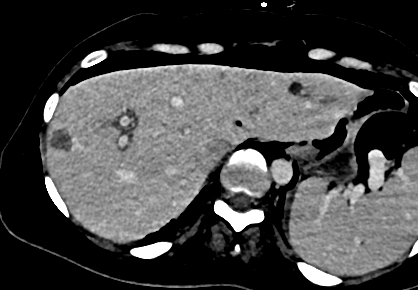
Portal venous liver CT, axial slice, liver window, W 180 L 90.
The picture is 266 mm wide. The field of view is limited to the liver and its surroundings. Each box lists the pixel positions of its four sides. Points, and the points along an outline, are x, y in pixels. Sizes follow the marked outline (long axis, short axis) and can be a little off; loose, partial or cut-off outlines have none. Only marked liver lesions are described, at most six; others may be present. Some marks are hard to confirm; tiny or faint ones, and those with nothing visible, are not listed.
On this image: This slice shows two marked liver lesions. (1) Poorly enhancing, hypoattenuating lesion, 15 by 14 mm, in the right lobe, outline (59, 129) (65, 131) (71, 140) (71, 146) (66, 151) (57, 150) (50, 144) (53, 132). (2) Hypoattenuating lesion, 9 mm, in the liver, outline (293, 82) (297, 82) (301, 85) (301, 89) (298, 94) (294, 94) (289, 90) (289, 86). Lesion 2 is too small to characterize. Lesion 1's attenuation is about 55 HU; the adjacent liver is about 100 HU.
Conclusion: Two liver lesions, the largest 1.5 cm on this slice.